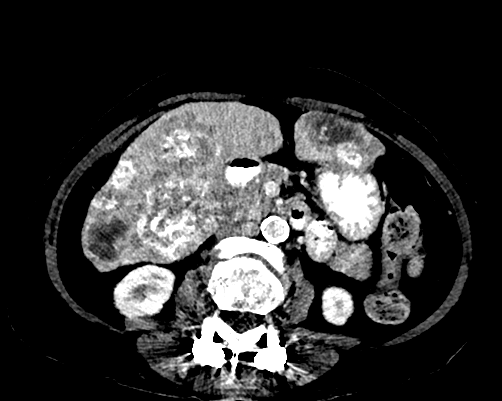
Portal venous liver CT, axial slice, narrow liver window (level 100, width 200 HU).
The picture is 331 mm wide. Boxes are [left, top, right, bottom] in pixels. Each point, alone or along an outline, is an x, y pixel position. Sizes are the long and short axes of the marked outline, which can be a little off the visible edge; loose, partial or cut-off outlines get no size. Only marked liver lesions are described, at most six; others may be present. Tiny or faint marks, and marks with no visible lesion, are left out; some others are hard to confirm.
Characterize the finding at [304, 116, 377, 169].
Heterogeneously enhancing lesion in the left hepatic lobe, about 52 x 29 mm. Its values run from about 40 to 185 HU.
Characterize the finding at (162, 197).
Large mass with heterogeneous enhancement mostly in the right hepatic lobe, subcapsular. It ranges from about 55 to 200 HU.